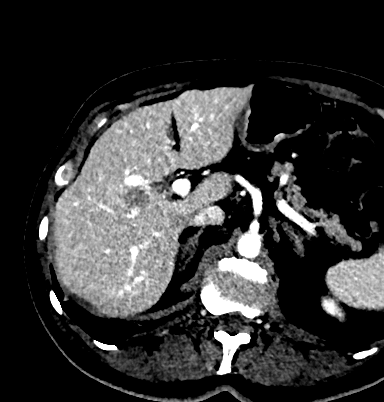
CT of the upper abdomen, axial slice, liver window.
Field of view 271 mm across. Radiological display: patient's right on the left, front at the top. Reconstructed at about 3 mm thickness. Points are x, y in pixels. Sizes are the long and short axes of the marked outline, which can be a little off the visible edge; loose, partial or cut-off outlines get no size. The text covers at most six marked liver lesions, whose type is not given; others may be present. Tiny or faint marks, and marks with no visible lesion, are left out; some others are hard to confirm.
Description: Hypoattenuating focal lesion in the right liver lobe, about 1.8 x 1.5 cm. It is hypoattenuating to the liver parenchyma by about 30 HU (85 versus 115 HU).
IMPRESSION: Hypoattenuating focal lesion in the right liver lobe, up to 1.8 cm here.